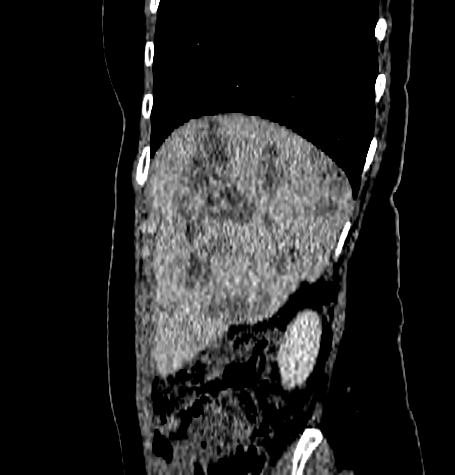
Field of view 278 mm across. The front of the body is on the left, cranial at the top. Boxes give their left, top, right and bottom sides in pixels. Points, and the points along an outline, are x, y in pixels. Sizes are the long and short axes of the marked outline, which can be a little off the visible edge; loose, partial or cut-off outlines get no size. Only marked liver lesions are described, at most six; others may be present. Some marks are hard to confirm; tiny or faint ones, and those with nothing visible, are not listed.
CT of the liver, portal venous phase, sagittal reconstruction, narrow liver window (level 80, width 180 HU).
- Findings: This plane shows at least five marked areas, which belong to at least two liver lesions. (1a) Large hypoattenuating part, in the right hepatic lobe, at (208, 199). (1b) Hypoattenuating part, in the right lobe, at (229, 309). (1c) Oval hypoattenuating part, 28 x 18 mm, in the right liver lobe, within left=260, top=148, right=288, bottom=192. (1d) 20 x 12 mm hypoattenuating, poorly enhancing part in the right hepatic lobe, within left=272, top=246, right=299, bottom=271. (2) Hypoattenuating, poorly enhancing lesion, in the right lobe, at (326, 208).
- Appearance: Part 1a is hypoattenuating to the liver parenchyma by about 30 HU (60 versus 90 HU). It enhances only in part, measuring from about 30 to 90 HU. It may consist of adjoining lesions.
- Impression: Multiple liver lesions in the right lobe. All are hypoattenuating to the liver.